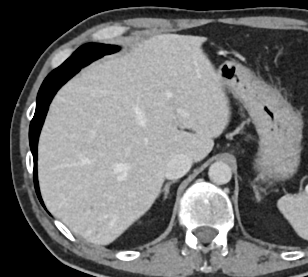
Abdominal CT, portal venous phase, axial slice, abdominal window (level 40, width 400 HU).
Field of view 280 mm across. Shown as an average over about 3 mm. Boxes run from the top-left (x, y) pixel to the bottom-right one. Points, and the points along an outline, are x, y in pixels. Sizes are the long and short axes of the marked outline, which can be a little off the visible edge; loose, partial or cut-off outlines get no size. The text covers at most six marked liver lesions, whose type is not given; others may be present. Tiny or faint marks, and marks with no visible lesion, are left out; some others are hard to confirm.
{"findings": "This slice shows a hypoattenuating lesion in the right liver lobe, toward the back, about 4 mm. It is too small to characterize.", "position": "(90, 207) to (93, 210).", "impression": "Hypoattenuating lesion in the right liver lobe, 4 mm on this slice."}